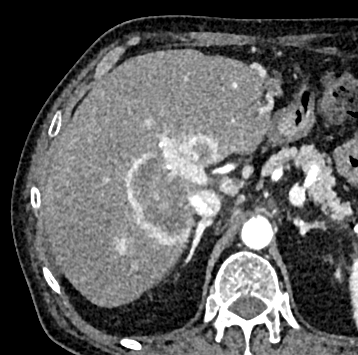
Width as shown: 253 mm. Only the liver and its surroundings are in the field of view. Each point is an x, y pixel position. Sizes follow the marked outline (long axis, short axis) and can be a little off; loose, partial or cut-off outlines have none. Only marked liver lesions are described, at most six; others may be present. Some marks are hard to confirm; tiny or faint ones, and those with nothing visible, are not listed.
CT of the liver, axial slice, soft-tissue window.
On this image: This slice shows two marked areas that join into one lesion outside it. (1a) 57 by 35 mm part mostly in the right hepatic lobe, at (162, 196). (1b) Part, in the liver, at (197, 150). Part 1a is heterogeneous, ranging from about 35 to 105 HU.